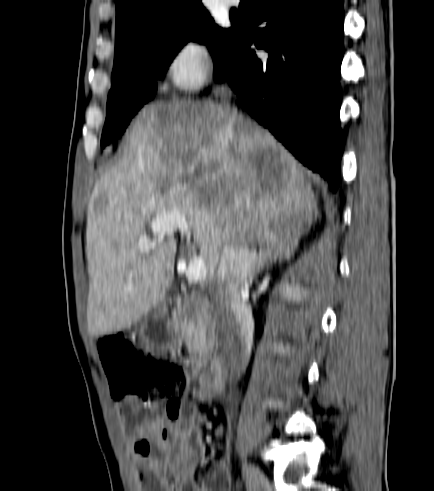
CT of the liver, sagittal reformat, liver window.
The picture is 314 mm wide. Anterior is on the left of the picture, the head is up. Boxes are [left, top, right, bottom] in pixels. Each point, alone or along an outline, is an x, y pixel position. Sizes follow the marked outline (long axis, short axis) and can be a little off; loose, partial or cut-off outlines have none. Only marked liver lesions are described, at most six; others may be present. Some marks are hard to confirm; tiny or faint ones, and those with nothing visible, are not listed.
There are at least three marked areas on this plane; they are parts of at least two liver lesions. (1a) Large hypoattenuating part, in the liver, at (183, 130). (1b) Mildly hypoattenuating part in the liver, at (285, 227). (2) Oval lesion, 16 x 10 mm, in the left hepatic lobe, within [92, 194, 107, 213]. Part 1a's attenuation is about 65 HU; the adjacent liver is about 85 HU. Its outline is notched, as when neighboring lesions touch.